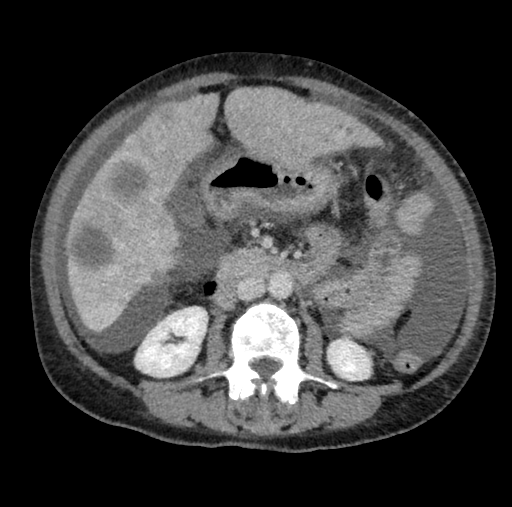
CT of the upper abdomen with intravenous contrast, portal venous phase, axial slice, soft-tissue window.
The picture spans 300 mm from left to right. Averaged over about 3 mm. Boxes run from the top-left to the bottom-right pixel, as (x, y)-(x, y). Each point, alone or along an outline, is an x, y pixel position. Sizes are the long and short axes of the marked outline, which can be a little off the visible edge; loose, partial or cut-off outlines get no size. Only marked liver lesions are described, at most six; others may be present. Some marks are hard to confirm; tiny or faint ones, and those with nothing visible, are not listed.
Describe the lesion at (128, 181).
Round poorly enhancing, hypoattenuating lesion mainly in the right lobe, about 2.4 x 2.3 cm. It measures about 45 HU against about 95 HU in the liver around it.
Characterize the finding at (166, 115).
Hypoattenuating lesion in the liver. It is larger on the slices below.
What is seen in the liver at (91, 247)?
Hypoattenuating, poorly enhancing lesion in the right hepatic lobe, about 2.8 x 2.5 cm. Its attenuation is about 35 HU; the adjacent liver is about 100 HU.